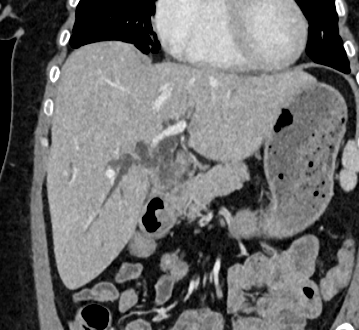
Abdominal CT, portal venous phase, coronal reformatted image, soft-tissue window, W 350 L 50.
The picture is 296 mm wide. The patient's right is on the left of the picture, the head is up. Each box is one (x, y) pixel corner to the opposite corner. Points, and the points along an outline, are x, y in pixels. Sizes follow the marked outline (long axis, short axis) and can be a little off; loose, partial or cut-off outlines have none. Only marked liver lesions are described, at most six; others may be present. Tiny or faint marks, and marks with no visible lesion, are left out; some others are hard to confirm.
Description: Hypoattenuating mass in the liver. It measures about 40 HU against about 80 HU in the liver around it. It enhances only in part, measuring from about 10 to 65 HU. Location on the image: (169, 171).
IMPRESSION: Hypoattenuating mass in the liver on this plane.